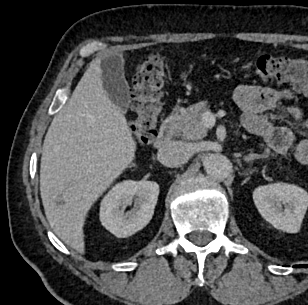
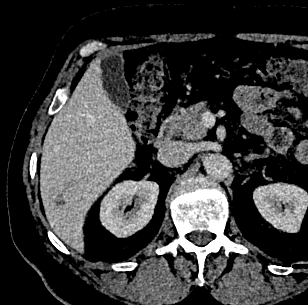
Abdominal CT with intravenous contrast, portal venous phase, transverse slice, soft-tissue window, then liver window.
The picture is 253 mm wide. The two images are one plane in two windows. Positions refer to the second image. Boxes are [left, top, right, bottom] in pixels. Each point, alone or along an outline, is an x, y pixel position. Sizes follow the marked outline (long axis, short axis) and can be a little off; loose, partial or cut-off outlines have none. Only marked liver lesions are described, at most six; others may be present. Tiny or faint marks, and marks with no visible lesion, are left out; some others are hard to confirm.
{"findings": "This slice shows a hypoattenuating, poorly enhancing lesion in the right liver lobe.", "appearance": "It measures about 55 HU against about 90 HU in the liver around it.", "position": "It lies at (58, 201).", "impression": "Hypoattenuating, poorly enhancing lesion in the right liver lobe on this slice."}